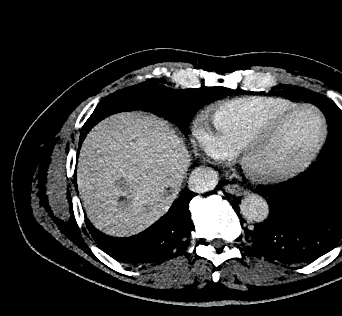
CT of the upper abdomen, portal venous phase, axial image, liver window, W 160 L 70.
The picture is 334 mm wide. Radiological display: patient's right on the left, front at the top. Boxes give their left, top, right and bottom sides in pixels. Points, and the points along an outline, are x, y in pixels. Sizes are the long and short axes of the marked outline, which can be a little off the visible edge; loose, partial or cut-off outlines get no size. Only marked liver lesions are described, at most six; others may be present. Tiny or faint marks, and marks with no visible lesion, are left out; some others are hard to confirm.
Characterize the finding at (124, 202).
Round hypoattenuating lesion in the right lobe, about 14 x 14 mm. It measures about 60 HU against about 85 HU in the liver around it.
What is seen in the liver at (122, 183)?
Rounded hypoattenuating lesion in the right liver lobe, about 13 x 12 mm. It measures about 65 HU against about 85 HU in the liver around it.
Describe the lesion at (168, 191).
Poorly enhancing, hypoattenuating focal lesion in the right liver lobe, about 10 x 9 mm. It measures about 55 HU against about 85 HU in the liver around it.